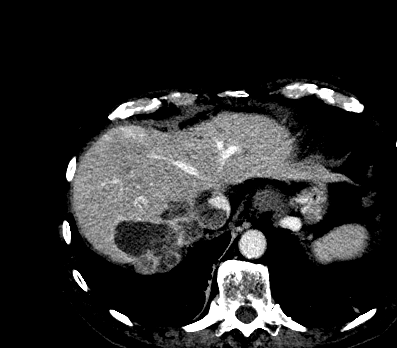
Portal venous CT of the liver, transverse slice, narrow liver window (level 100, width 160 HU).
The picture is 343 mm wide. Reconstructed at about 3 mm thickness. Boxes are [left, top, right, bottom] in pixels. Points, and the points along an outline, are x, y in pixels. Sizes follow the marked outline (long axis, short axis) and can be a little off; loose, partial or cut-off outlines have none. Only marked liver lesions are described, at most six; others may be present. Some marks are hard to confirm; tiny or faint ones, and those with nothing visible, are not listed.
{"findings": "Large hypoattenuating lesion mainly in the right lobe.", "appearance": "Its attenuation is about 60 HU; the adjacent liver is about 110 HU. It is partially enhancing, ranging from about 35 to 95 HU. It could be a cluster of lesions or two adjacent lesions that have merged.", "position": "(150, 243).", "impression": "Large hypoattenuating lesion mainly in the right lobe on this slice."}